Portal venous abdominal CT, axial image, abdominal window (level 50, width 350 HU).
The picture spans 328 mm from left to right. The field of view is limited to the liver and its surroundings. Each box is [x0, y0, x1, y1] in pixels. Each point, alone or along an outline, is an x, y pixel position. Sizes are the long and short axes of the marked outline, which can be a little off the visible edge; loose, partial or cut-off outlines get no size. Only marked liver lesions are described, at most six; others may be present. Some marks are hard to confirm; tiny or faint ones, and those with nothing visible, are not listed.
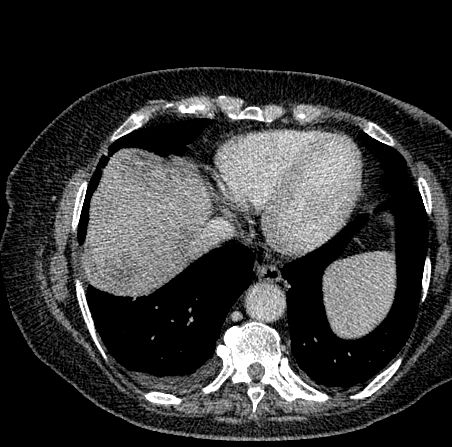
Description: At least two marked liver lesions are seen on this slice. (1) Hypoattenuating lesion, in the liver, abutting the liver capsule, at (163, 175). (2) 25 by 22 mm poorly enhancing, hypoattenuating lesion in the right lobe, within [106, 258, 139, 287]. Lesion 1's attenuation is about 55 HU; the adjacent liver is about 80 HU.
Impression: Multiple liver lesions.